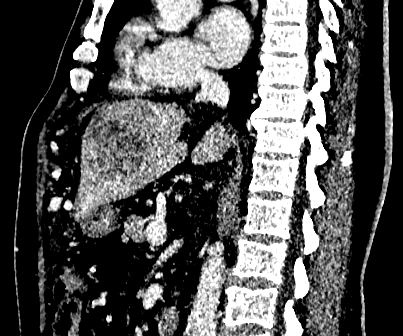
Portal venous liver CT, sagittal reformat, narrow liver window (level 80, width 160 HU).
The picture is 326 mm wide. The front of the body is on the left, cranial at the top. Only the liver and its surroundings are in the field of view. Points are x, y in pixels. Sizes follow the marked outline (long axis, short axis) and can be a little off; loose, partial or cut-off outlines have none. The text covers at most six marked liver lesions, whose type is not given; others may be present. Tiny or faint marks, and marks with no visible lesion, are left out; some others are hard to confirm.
- Findings: A hypoattenuating lesion is seen in the left liver lobe, subcapsular; it measures about 71 x 57 mm on this plane.
- Appearance: It measures about 75 HU against about 95 HU in the liver around it. It is partially enhancing, ranging from about 35 to 105 HU.
- Impression: Hypoattenuating lesion, 7.1 cm, in the left liver lobe.